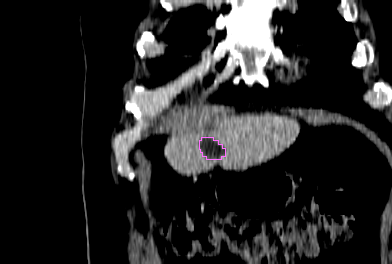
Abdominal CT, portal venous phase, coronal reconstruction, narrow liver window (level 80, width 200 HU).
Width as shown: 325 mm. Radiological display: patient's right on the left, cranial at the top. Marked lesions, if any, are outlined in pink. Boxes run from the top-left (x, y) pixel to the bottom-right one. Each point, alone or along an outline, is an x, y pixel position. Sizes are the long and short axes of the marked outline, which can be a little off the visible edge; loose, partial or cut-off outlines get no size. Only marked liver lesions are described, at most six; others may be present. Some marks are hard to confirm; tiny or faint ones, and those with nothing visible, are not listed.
- Findings: There is a hypoattenuating lesion in the left liver lobe, measuring about 23 by 16 mm.
- Appearance: Its attenuation is about 15 HU; the adjacent liver is about 90 HU.
- Impression: Hypoattenuating lesion, 2.3 cm, in the left liver lobe.